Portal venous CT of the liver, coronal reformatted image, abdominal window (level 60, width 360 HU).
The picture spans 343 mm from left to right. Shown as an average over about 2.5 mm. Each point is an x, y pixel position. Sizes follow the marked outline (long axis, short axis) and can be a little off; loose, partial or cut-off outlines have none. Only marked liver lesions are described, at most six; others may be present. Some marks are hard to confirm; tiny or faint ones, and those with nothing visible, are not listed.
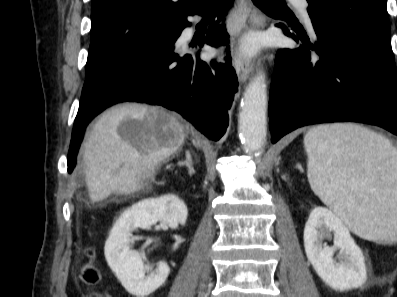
Findings: There is a hypoattenuating, poorly enhancing mass in the right hepatic lobe, measuring about 5.6 x 3.9 cm. It measures about 50 HU against about 115 HU in the liver around it.
Impression: Hypoattenuating, poorly enhancing mass in the right hepatic lobe, up to 5.6 cm here.